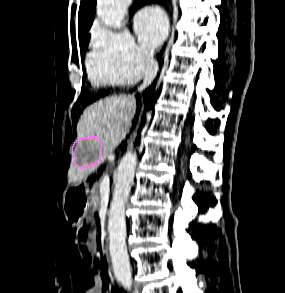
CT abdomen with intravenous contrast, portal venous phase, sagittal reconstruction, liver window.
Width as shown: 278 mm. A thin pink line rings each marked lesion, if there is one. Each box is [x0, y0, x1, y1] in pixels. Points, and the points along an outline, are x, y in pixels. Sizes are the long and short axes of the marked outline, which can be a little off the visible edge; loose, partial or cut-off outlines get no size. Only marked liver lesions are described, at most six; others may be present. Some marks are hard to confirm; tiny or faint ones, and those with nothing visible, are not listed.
A hypoattenuating lesion is seen mainly in the left lobe; it measures about 33 x 28 mm on this plane. It measures about 90 HU against about 115 HU in the liver around it.